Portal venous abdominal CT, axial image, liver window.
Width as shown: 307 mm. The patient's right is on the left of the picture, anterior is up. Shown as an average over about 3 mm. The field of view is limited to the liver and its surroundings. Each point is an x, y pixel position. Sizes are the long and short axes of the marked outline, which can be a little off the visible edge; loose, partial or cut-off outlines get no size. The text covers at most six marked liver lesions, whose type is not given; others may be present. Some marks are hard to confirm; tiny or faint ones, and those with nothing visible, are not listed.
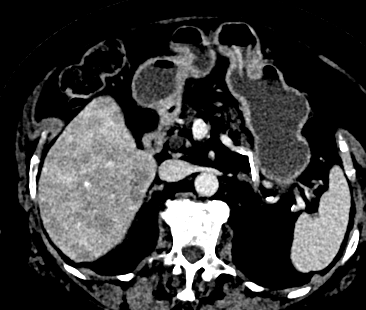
Findings: There are at least six marked areas on this slice; they are parts of at least four liver lesions. (1a) Hypoattenuating part, mainly in the right lobe, at (141, 175). This slice passes near its lower end. (1b) Hypoattenuating part in the liver, subcapsular, at (106, 104). It is larger on the slices above. (1c) Hypoattenuating part, in the right lobe, posteriorly, subcapsular, at (79, 253). It is larger on the slices above. (2) Hypoattenuating lesion, in the right liver lobe, at (112, 154). This slice passes near its upper end. (3) 17 by 11 mm ovoid hypoattenuating lesion in the right lobe, toward the back, at (102, 223). (4) Mildly hypoattenuating lesion in the right lobe, posteriorly, at (53, 225). This slice passes near its upper end. Part 1a measures about 70 HU against about 90 HU in the liver around it.
Conclusion: Multiple liver lesions. All are hypoattenuating to the liver.